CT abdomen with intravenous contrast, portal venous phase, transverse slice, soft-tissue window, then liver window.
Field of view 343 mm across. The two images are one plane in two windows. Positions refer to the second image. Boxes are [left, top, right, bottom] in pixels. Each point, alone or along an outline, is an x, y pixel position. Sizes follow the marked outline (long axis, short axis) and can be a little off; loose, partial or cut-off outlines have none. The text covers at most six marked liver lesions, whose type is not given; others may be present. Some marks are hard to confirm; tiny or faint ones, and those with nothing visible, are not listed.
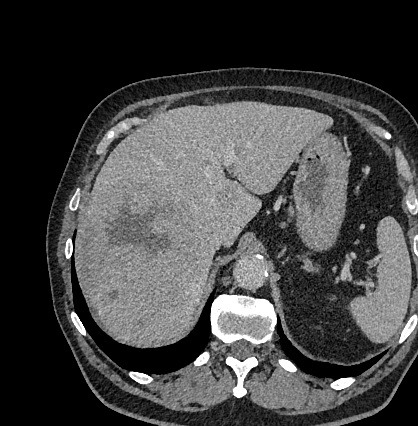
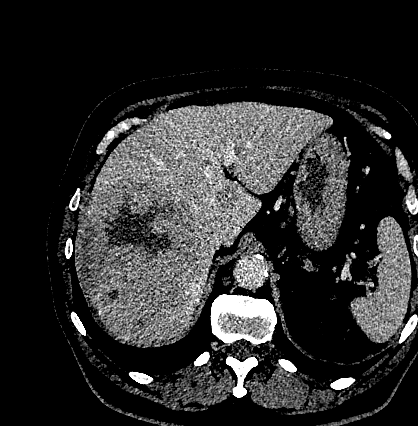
Two focal liver lesions are marked on this slice. (1) 124 by 98 mm heterogeneously enhancing lesion mainly in the right lobe, outline 128,180 162,191 175,201 183,203 191,214 186,227 194,235 199,247 195,288 187,306 174,320 157,327 132,327 111,317 95,293 90,269 83,265 80,234 89,209 97,201 95,193. (2) Hypoattenuating lesion, 17 by 16 mm, in the left hepatic lobe, outline 227,187 232,189 237,196 232,206 222,206 217,200 217,193. Lesion 1 enhances only in part, measuring from about 15 to 95 HU.